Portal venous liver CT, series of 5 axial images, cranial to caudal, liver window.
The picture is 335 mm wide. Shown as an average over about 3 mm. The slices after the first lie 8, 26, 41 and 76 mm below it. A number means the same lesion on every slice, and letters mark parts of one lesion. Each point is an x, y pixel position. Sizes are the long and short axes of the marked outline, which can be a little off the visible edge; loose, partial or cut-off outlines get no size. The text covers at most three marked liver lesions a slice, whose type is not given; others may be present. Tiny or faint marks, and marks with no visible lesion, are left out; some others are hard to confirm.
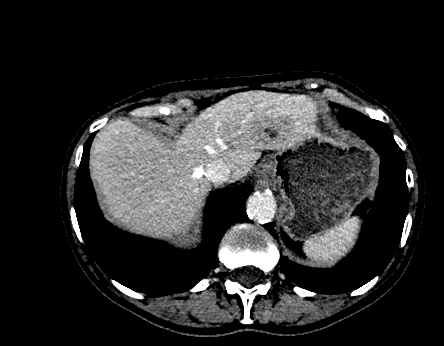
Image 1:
(1) There is a hypoattenuating lesion in the left hepatic lobe. It measures about 95 HU against about 115 HU in the liver around it. Location on the image: (280, 129).
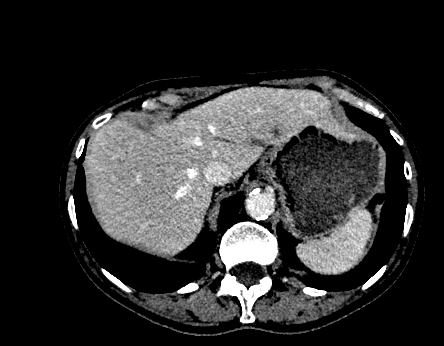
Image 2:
(1) Hypoattenuating lesion in the left hepatic lobe. It is larger on the slices above. Location on the image: (276, 132).
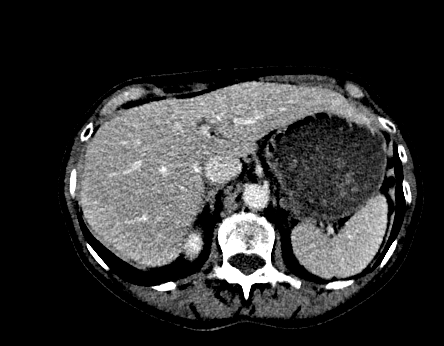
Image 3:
No marked lesion here. Liver attenuation is about 105 HU.
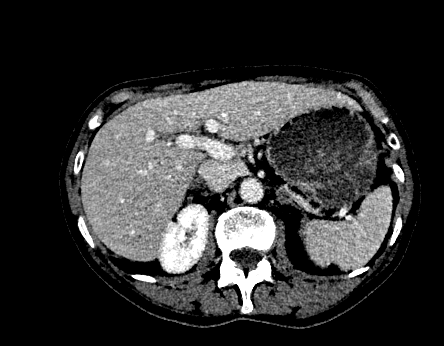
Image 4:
No liver lesion is outlined on this slice. Liver attenuation is about 105 HU.
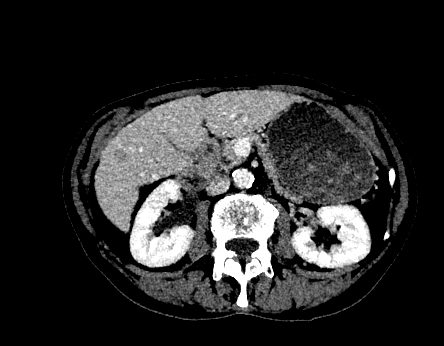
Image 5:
(2) An ovoid mildly hypoattenuating lesion is seen in the right lobe; it measures about 12 x 9 mm on this slice. Its attenuation is about 95 HU; the adjacent liver is about 110 HU. Location on the image: (119, 154).
Impression: These slices show two marked liver lesions in both lobes.